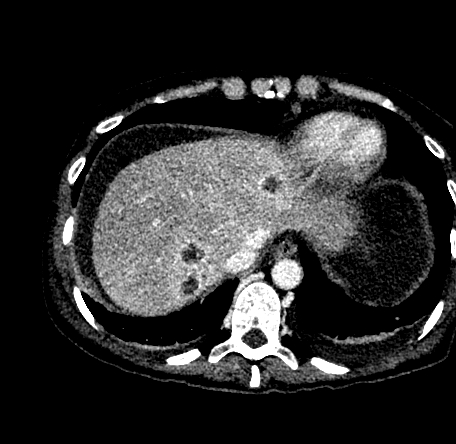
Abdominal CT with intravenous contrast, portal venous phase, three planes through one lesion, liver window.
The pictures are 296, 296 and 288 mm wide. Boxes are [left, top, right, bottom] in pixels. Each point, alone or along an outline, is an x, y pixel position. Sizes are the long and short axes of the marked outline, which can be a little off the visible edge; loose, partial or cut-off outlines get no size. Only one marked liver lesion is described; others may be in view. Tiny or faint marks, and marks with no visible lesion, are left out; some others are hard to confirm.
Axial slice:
Round poorly enhancing, hypoattenuating lesion in the liver, about 14 by 12 mm. It is hypoattenuating to the liver parenchyma by about 75 HU (50 versus 125 HU). Its bounding box is [182, 244, 202, 262].
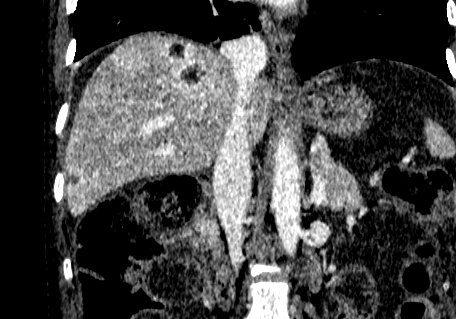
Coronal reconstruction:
14 by 12 mm. Location on the image: [182, 65, 202, 84].
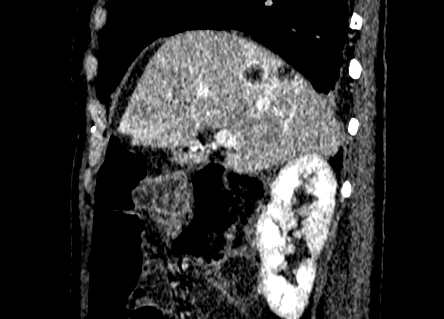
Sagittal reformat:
12 by 12 mm. Its bounding box is [244, 65, 262, 82].
IMPRESSION: The lesion spans 14 mm transverse, 12 mm anteroposterior and 13 mm craniocaudal, volume about 0.95 mL.